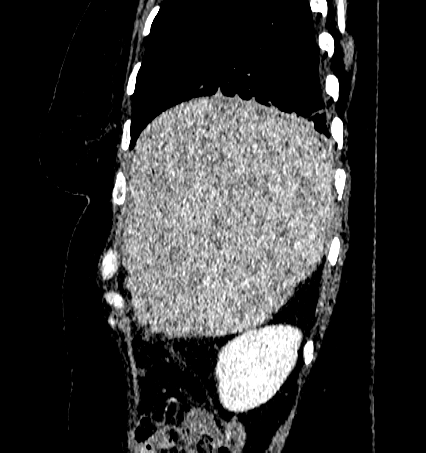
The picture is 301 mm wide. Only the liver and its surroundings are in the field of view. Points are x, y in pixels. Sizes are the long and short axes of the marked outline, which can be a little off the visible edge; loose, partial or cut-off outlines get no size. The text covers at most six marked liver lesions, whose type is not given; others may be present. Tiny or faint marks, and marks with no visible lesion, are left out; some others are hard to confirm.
Abdominal CT, sagittal reconstruction, narrow liver window (level 50, width 180 HU).
- Findings: This plane shows at least two marked liver lesions. (1) Hypoattenuating lesion, in the right liver lobe, posteriorly, at (303, 202). (2) 7 mm hypoattenuating lesion in the right hepatic lobe, toward the back, at (287, 271).
- Appearance: Lesion 1's attenuation is about 60 HU; the adjacent liver is about 80 HU.
- Impression: Multiple liver lesions in the right lobe.